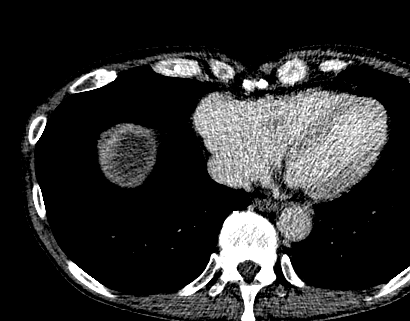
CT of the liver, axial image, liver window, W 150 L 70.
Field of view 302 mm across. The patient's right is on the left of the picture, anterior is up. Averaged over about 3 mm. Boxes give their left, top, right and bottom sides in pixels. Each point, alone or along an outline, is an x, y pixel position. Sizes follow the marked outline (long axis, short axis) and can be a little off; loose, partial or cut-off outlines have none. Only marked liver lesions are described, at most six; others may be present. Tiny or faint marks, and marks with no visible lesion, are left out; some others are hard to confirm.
There is a hypoattenuating mass lesion in the right hepatic lobe, subcapsular. This slice passes near its upper end. It measures about 30 HU against about 100 HU in the liver around it. It lies at (133, 154).